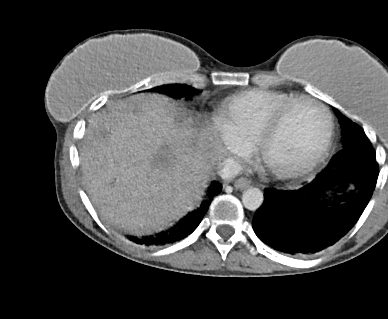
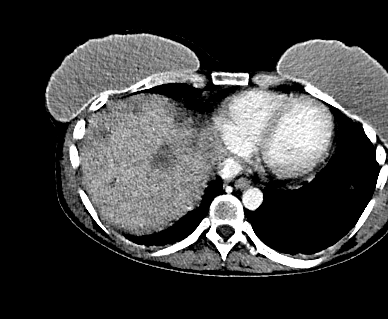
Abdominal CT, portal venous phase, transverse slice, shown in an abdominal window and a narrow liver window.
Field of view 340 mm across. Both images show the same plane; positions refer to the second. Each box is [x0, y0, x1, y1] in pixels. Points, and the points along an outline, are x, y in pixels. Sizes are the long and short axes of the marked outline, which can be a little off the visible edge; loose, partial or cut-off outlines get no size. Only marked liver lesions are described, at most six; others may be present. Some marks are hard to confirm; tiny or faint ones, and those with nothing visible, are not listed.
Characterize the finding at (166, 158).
Hypoattenuating focal lesion mostly in the right hepatic lobe, about 29 x 24 mm. It measures about 55 HU against about 80 HU in the liver around it.
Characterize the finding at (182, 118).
Poorly enhancing, hypoattenuating focal lesion in the liver. It is larger on the slices below. It measures about 45 HU against about 80 HU in the liver around it.
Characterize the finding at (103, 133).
Ovoid hypoattenuating focal lesion in the right hepatic lobe, about 12 x 8 mm. It is hypoattenuating to the liver parenchyma by about 30 HU (50 versus 80 HU).